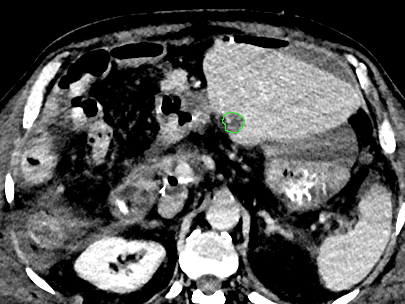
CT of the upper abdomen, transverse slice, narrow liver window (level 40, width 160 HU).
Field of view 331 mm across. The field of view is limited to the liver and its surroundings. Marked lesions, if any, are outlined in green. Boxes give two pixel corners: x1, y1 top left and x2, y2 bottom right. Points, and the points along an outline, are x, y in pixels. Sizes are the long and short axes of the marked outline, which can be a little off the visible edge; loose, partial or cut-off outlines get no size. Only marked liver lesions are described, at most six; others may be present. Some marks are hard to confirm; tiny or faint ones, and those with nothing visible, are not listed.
On this image: Round focal lesion in the liver, about 1.7 x 1.6 cm.
Summary: Round focal lesion, 1.7 cm, in the liver.